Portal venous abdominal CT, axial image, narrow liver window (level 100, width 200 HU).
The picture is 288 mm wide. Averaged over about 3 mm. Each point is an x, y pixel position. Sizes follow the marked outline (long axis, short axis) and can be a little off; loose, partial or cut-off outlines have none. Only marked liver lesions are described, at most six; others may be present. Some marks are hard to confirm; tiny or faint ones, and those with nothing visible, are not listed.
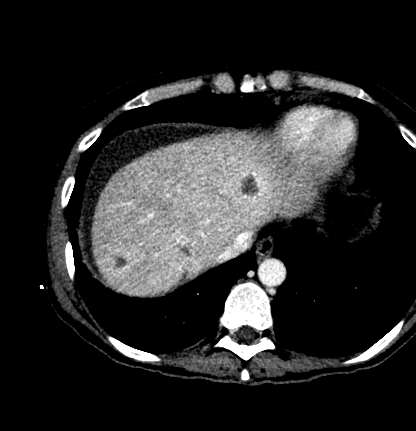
Three marked liver lesions are seen on this slice. (1) 13 x 12 mm rounded hypoattenuating focal lesion in the left hepatic lobe, at (249, 186). (2) Hypoattenuating lesion, 8 mm, in the right lobe, at (120, 261). (3) Hypoattenuating focal lesion in the liver, at (184, 249). This slice passes near its upper end. Lesion 2 is too small to characterize. Lesion 1's attenuation is about 65 HU; the adjacent liver is about 140 HU. It is well defined.